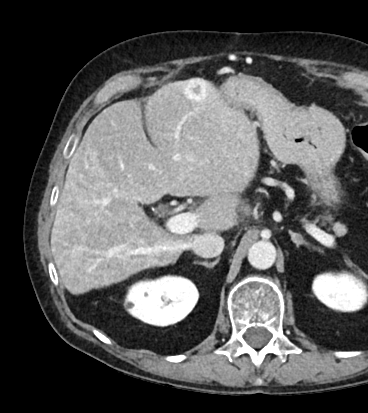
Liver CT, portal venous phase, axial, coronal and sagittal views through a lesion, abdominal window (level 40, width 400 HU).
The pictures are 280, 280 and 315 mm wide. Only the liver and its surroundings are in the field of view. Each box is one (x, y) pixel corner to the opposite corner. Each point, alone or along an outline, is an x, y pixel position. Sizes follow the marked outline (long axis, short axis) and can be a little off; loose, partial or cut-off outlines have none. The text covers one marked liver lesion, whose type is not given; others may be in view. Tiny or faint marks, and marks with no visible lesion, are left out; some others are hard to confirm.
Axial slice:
Hyperattenuating lesion in the left lobe, subcapsular, about 16 x 15 mm. Its attenuation is about 180 HU; the adjacent liver is about 130 HU. Position: (186, 79) to (204, 98).
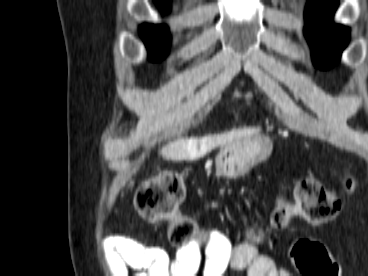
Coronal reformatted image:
15 x 14 mm. Location on the image: (186, 139) to (204, 157).
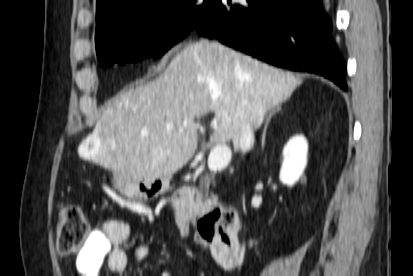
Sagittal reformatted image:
17 x 13 mm. It lies within (79, 139) to (98, 157).
Summary: The lesion has a longest axial diameter of 16 mm over all slices, spans 16 mm from top to bottom and holds about 1.6 mL.